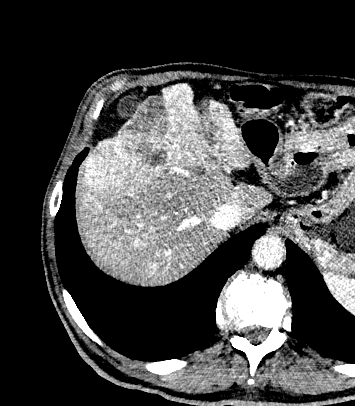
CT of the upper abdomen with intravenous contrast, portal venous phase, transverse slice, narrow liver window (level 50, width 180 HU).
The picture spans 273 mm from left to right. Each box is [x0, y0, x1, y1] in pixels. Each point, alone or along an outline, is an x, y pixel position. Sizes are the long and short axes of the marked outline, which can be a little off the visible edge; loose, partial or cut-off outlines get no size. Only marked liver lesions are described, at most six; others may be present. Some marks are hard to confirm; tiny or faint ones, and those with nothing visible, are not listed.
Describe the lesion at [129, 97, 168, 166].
Oval hypoattenuating lesion in the liver, about 5.4 x 3.0 cm. Its attenuation is about 65 HU; the adjacent liver is about 95 HU. It is partially enhancing, ranging from about 30 to 100 HU.
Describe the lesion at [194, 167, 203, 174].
Hypoattenuating lesion in the liver, about 0.8 x 0.6 cm. It is too small to characterize.